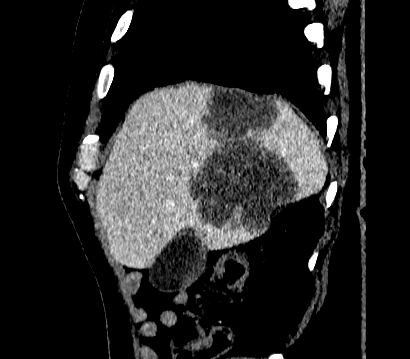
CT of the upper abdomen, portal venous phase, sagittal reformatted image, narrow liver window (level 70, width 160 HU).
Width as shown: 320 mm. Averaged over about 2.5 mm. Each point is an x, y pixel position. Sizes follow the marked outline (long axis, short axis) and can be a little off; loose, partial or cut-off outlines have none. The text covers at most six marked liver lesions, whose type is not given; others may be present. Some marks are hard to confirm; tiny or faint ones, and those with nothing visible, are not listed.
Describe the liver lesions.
This plane shows a large lobulated hypoattenuating lesion in the right liver lobe, subcapsular.
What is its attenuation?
It measures about 30 HU against about 95 HU in the liver around it. It may consist of adjoining lesions.
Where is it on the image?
Location on the image: (240, 186).